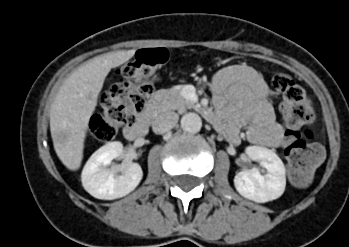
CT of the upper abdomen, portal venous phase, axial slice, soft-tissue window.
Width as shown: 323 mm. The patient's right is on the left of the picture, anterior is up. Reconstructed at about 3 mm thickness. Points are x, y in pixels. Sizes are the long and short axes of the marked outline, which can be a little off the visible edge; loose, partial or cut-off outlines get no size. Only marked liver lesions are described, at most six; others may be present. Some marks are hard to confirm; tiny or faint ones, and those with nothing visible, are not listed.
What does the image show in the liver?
This slice shows two marked liver lesions. (1) 15 by 13 mm hypoattenuating focal lesion in the right hepatic lobe, at (62, 136). (2) 7 mm hypoattenuating focal lesion in the right hepatic lobe, at (89, 96). Lesion 2 is too small to characterize.
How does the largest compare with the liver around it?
Lesion 1's attenuation is about 80 HU; the adjacent liver is about 110 HU.